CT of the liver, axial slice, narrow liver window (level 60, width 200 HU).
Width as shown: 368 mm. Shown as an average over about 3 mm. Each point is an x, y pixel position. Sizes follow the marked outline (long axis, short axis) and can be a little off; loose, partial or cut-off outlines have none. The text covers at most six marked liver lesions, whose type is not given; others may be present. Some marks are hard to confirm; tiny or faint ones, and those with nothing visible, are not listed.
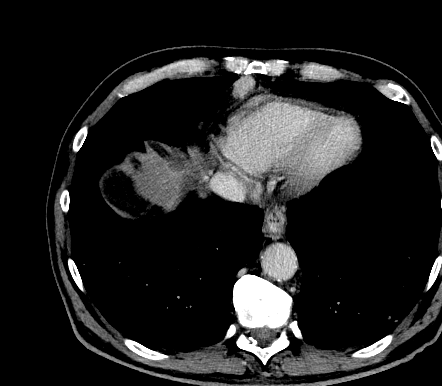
- Findings: There is a hypoattenuating lesion mainly in the right lobe, subcapsular. It is larger on the slices below.
- Appearance: Its attenuation is about 45 HU; the adjacent liver is about 95 HU.
- Position: (159, 182).
- Impression: Hypoattenuating lesion mainly in the right lobe on this slice.